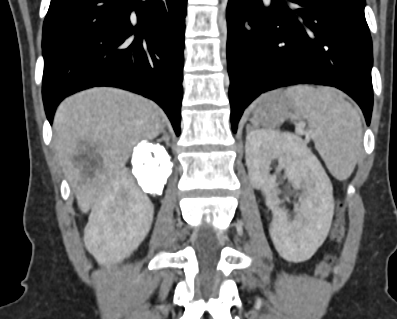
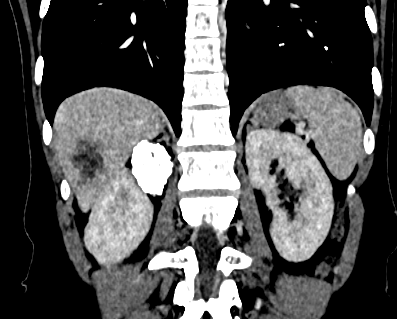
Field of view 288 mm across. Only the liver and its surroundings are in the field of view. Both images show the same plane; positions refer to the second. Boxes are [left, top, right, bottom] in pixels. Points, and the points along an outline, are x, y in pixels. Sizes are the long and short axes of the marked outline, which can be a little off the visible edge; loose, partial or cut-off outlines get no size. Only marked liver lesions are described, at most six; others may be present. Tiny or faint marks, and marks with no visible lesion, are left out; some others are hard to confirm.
Liver CT, portal venous phase, coronal reformatted image, shown in an abdominal window and a narrow liver window.
FINDINGS: A hypoattenuating mass is seen in the right liver lobe. It is hypoattenuating to the liver parenchyma by about 40 HU (55 versus 95 HU). It is partially enhancing, ranging from about 15 to 95 HU. It lies at (89, 157).
IMPRESSION: Hypoattenuating mass in the right liver lobe on this plane.